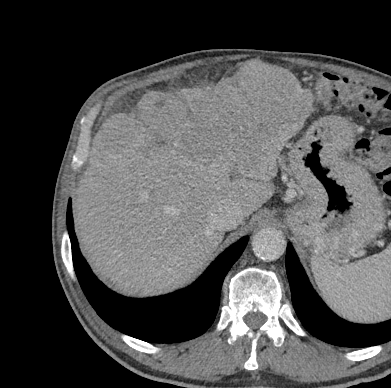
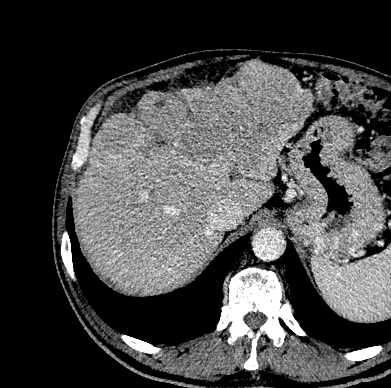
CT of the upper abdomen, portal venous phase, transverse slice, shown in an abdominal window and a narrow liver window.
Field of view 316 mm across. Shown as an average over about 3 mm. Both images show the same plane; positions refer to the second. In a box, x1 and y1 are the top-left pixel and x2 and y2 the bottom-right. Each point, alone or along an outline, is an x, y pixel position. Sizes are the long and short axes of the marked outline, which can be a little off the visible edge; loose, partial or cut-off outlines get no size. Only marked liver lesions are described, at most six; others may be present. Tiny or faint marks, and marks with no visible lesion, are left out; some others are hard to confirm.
On this image: Large lobulated mildly hypoattenuating lesion mostly in the left hepatic lobe. It measures about 65 HU against about 75 HU in the liver around it. It may consist of adjoining lesions. Position: (204, 128).
Conclusion: Large lobulated mildly hypoattenuating lesion mostly in the left hepatic lobe.